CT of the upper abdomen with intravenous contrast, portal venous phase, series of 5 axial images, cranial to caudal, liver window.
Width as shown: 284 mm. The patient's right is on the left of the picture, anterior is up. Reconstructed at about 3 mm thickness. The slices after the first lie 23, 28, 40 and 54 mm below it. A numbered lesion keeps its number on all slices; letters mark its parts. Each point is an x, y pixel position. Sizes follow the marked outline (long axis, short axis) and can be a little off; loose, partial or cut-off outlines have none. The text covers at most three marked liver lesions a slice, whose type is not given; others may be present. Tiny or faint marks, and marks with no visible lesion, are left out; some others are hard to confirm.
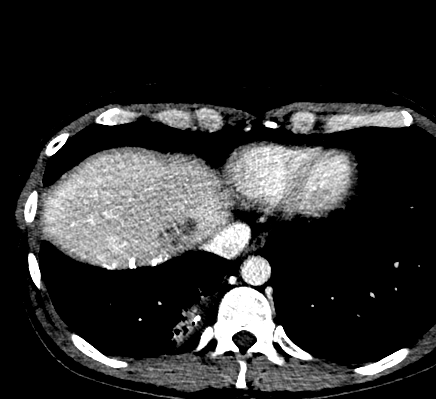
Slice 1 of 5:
(1) There is a hypoattenuating lesion in the liver. Its attenuation is about 75 HU; the adjacent liver is about 115 HU. It lies at (175, 236).
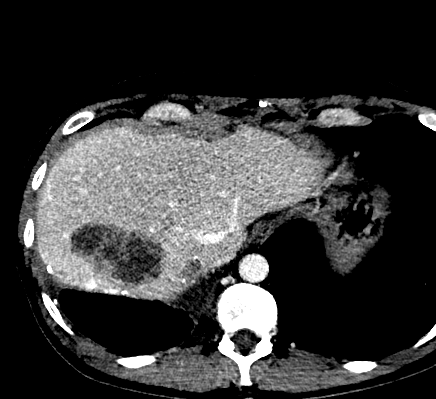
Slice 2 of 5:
Two marked liver lesions are seen on this slice. (2) Oval hypoattenuating lesion, 63 by 37 mm, in the right hepatic lobe, at (129, 259). (3) 12 by 10 mm hypoattenuating lesion in the liver, at (192, 270). Lesion 2 measures about 50 HU against about 115 HU in the liver around it. It is partially enhancing, ranging from about 30 to 85 HU.
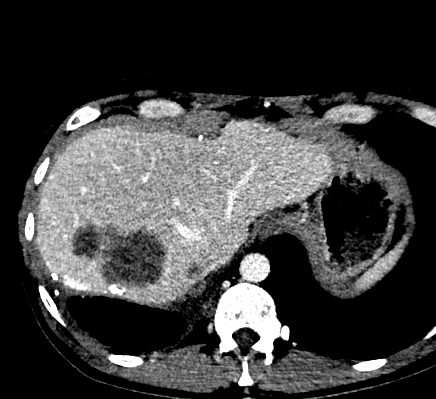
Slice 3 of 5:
This slice shows two marked liver lesions. (2) 62 by 41 mm hypoattenuating lesion in the right liver lobe, at (135, 258). (3) Hypoattenuating focal lesion, 8 mm, in the liver, at (195, 269). Lesion 2 is hypoattenuating to the liver parenchyma by about 65 HU (50 versus 115 HU). It enhances only in part, measuring from about 30 to 90 HU.
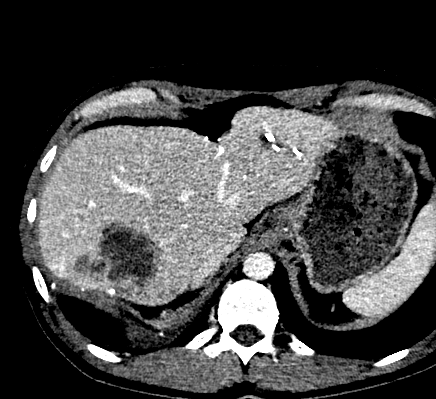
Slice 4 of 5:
(2) A hypoattenuating mass is seen in the right hepatic lobe, posteriorly; it measures about 56 by 41 mm on this slice. It measures about 50 HU against about 110 HU in the liver around it. It enhances only in part, measuring from about 30 to 90 HU.
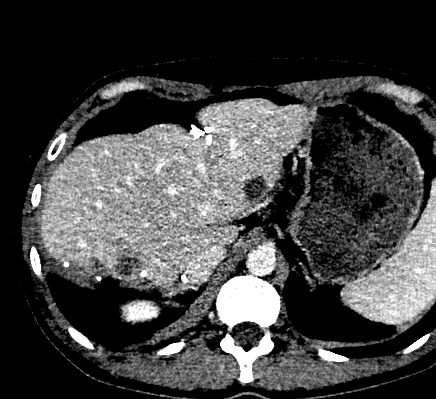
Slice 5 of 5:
This slice shows three marked areas, which belong to two liver lesions. (2a) Hypoattenuating, poorly enhancing part in the right lobe, toward the back, at (126, 262). This slice passes near its lower end. (4) 17 by 15 mm round hypoattenuating focal lesion in the liver, at (254, 189). (2b) Hypoattenuating part, in the right lobe, posteriorly, at (97, 266). This slice passes near its lower end. Part 2a is hypoattenuating to the liver parenchyma by about 50 HU (60 versus 110 HU).
IMPRESSION: Four liver lesions are marked in the scan.